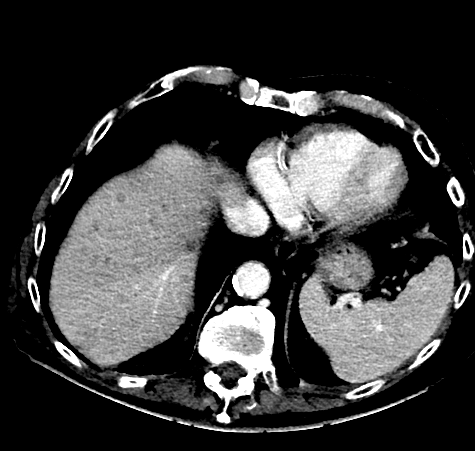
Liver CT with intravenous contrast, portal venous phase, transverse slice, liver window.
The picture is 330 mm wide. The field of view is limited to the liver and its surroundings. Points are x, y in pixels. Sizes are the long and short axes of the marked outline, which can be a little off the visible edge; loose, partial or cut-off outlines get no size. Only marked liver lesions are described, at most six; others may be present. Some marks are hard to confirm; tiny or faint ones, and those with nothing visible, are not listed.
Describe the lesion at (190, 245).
Hypoattenuating lesion in the liver, about 0.7 cm. It is too small to characterize.
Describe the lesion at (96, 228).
Hypoattenuating focal lesion in the right liver lobe, about 0.3 cm. It is too small to characterize.